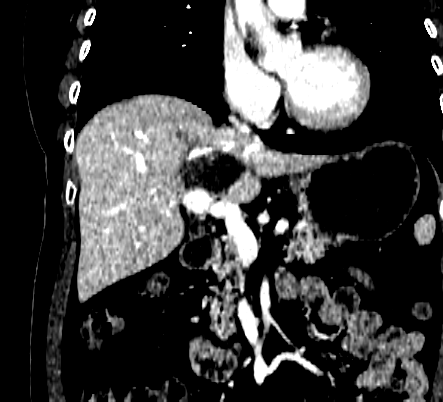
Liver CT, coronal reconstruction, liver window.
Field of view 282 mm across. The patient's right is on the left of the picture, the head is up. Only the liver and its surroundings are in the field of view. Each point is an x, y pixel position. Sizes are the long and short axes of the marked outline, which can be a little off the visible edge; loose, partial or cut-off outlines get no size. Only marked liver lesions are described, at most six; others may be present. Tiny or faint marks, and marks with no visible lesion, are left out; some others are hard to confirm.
This plane shows a hypoattenuating lesion in the liver, about 39 by 28 mm. It measures about 30 HU against about 130 HU in the liver around it. Its attenuation is heterogeneous. It is well defined.